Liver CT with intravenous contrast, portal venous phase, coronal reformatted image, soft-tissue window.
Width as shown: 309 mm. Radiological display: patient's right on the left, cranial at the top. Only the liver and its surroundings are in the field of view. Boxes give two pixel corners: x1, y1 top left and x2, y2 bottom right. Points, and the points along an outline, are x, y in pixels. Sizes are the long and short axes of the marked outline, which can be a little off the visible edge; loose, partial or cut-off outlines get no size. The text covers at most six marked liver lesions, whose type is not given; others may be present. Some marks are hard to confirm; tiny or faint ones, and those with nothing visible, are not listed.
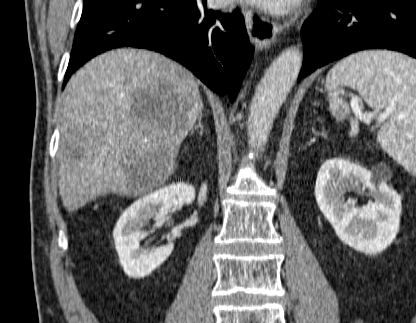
FINDINGS: There are three marked areas on this plane; they are parts of two liver lesions. (1a) Ovoid hypoattenuating, poorly enhancing part, 47 x 36 mm, in the right liver lobe, outline 153,77 166,79 172,83 181,95 188,97 192,101 192,106 187,113 186,126 175,134 163,134 150,124 136,118 131,110 131,95 133,91 143,81 152,79. (1b) 45 x 35 mm ovoid hypoattenuating, poorly enhancing part in the right lobe, subcapsular, outline 157,146 168,146 172,152 173,167 170,173 161,183 159,183 156,187 150,189 149,191 145,191 144,193 129,193 125,187 124,174 121,171 119,165 121,156 123,154 126,154 127,152 130,152 131,150 152,150. (2) Hypoattenuating, poorly enhancing focal lesion, in the right hepatic lobe, at (75, 153). Part 1a is hypoattenuating to the liver parenchyma by about 40 HU (40 versus 80 HU).
Impression: Multiple liver lesions in the right lobe, up to 4.7 cm here. All are hypoattenuating to the liver.